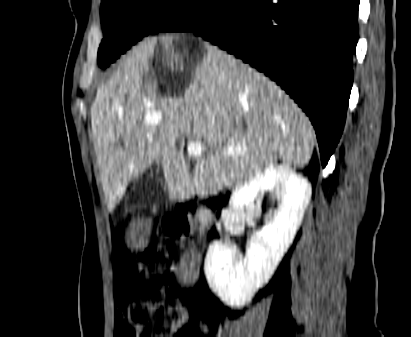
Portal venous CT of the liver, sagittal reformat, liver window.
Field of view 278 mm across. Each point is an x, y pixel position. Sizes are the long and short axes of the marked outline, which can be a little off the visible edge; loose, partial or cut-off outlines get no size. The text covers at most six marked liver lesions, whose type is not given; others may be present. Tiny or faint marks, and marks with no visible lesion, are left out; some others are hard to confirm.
On this image: This plane shows a hypoattenuating mass lesion in the liver, subcapsular, about 49 x 39 mm. It is hypoattenuating to the liver parenchyma by about 60 HU (50 versus 110 HU). It is partially enhancing, ranging from about 30 to 85 HU.
Impression: Hypoattenuating mass lesion, 4.9 cm, in the liver.